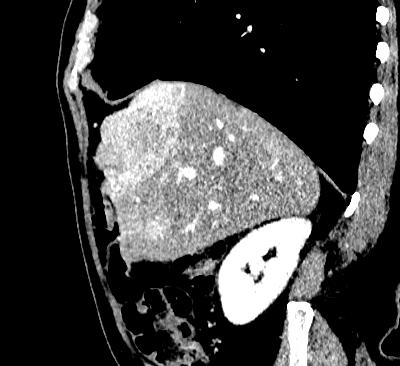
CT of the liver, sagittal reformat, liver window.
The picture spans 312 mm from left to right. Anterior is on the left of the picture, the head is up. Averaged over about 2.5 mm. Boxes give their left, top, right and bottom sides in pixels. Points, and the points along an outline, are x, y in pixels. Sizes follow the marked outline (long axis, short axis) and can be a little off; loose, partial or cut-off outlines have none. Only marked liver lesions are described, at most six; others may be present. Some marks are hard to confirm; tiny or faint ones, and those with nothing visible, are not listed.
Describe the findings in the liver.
This plane shows at least three marked liver lesions. (1) Large faintly hyperattenuating lesion in the liver, at (139, 139). (2) 1.8 x 1.6 cm hyperattenuating focal lesion in the right hepatic lobe, within left=143, top=219, right=164, bottom=237. (3) Focal lesion, in the liver, at (175, 93).
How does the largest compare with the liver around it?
Lesion 1 measures about 95 HU against about 85 HU in the liver around it. Its outline is notched, as when neighboring lesions touch.